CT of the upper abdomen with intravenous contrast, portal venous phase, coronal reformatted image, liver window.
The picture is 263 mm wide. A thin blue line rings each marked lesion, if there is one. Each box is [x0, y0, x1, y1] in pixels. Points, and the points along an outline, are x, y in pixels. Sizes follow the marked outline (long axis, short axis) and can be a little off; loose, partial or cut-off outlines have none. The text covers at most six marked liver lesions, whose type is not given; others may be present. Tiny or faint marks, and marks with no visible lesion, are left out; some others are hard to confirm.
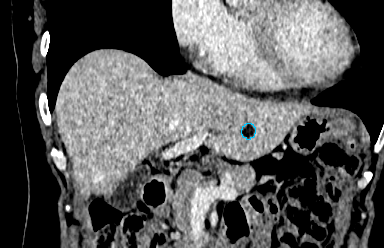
Description: There is a hypoattenuating lesion in the left liver lobe, measuring about 10 by 9 mm. It measures about 5 HU against about 90 HU in the liver around it. It is well defined.
Impression: Hypoattenuating lesion in the left liver lobe, 1.0 cm on this plane.